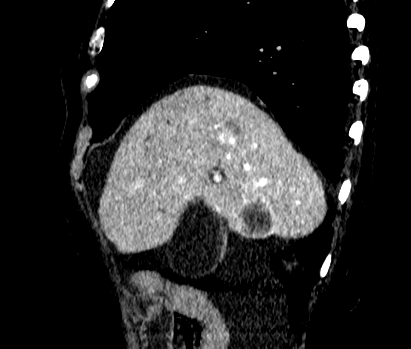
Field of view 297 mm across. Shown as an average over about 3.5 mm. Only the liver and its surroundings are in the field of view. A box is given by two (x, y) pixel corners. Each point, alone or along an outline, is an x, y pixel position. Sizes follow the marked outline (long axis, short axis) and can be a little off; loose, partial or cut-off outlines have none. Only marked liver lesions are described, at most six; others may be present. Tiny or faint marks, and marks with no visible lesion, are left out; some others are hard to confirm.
Portal venous CT of the liver, sagittal reformat, liver window.
Description: At least two marked liver lesions are seen on this plane. (1) Poorly enhancing, hypoattenuating lesion, 25 by 22 mm, in the right liver lobe, within (241, 202)-(271, 234). (2) Round slightly hyperattenuating focal lesion, 16 by 15 mm, in the right lobe, within (219, 122)-(239, 143). Lesion 1's attenuation is about 50 HU; the adjacent liver is about 105 HU.
Impression: Multiple liver lesions in the right lobe, up to 2.5 cm here.